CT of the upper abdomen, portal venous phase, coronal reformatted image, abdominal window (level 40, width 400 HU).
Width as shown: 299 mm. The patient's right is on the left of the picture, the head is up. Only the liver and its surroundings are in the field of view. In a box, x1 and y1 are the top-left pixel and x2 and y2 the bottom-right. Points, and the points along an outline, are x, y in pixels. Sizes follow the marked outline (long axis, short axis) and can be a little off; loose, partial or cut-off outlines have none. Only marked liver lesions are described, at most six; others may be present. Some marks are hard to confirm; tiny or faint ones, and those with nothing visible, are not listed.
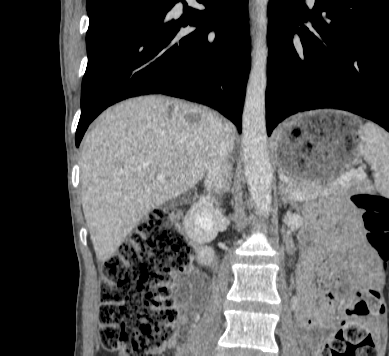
Description: Two focal liver lesions are marked on this plane. (1) Ovoid poorly enhancing, hypoattenuating focal lesion, 13 x 10 mm, in the liver, within x1=186 y1=112 x2=201 y2=123. (2) Hypoattenuating focal lesion, in the right liver lobe, at (169, 111). Only its margin lies in this plane. Lesion 1 is hypoattenuating to the liver parenchyma by about 55 HU (45 versus 100 HU). Its margin is well defined.
IMPRESSION: Multiple liver lesions, up to 1.3 cm here.